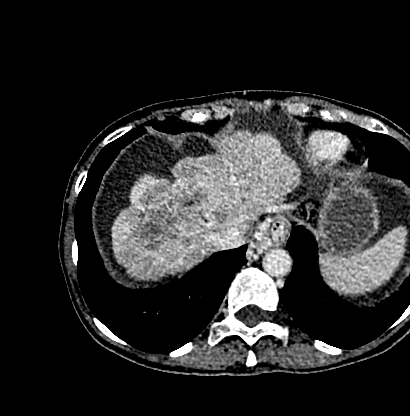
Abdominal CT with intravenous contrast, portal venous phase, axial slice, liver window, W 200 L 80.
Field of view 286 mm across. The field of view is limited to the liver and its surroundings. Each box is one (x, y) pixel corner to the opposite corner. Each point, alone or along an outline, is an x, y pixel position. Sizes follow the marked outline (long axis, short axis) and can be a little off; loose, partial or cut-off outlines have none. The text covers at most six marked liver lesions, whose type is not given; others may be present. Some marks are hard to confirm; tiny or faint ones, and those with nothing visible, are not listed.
Large slightly hypoattenuating mass lesion in the liver. Its attenuation is about 90 HU; the adjacent liver is about 105 HU. It enhances unevenly, from about 55 to 125 HU. Location on the image: (168, 211).